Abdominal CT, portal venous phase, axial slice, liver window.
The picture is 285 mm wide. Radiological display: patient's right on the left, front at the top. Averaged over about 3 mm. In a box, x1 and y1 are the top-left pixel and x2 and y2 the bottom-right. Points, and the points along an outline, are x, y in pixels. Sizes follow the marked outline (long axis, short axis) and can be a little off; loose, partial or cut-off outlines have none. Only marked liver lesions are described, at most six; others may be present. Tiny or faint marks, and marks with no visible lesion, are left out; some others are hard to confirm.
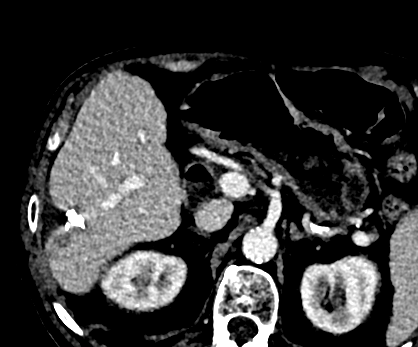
Description: A hypoattenuating focal lesion is seen in the right lobe, toward the back; it measures about 1.3 x 1.0 cm on this slice. Its attenuation is about 80 HU; the adjacent liver is about 110 HU. Its outline runs through 65,232 69,234 70,240 66,246 59,247 53,242 53,238 55,235.
Conclusion: Hypoattenuating focal lesion, 1.3 cm, in the right lobe.